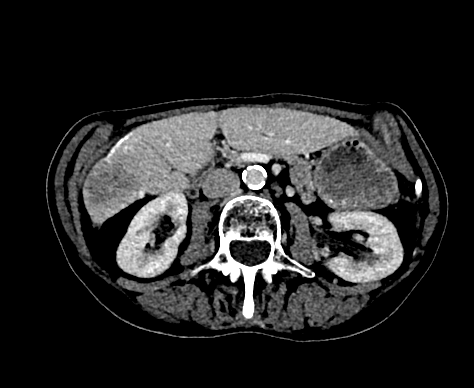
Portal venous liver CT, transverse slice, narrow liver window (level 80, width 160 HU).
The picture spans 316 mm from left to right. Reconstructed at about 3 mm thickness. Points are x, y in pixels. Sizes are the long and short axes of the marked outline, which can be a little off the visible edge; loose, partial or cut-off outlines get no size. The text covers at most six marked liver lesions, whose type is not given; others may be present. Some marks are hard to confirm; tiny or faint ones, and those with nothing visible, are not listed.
Findings: A hypoattenuating mass is seen in the right hepatic lobe; it measures about 40 by 31 mm on this slice. It is hypoattenuating to the liver parenchyma by about 20 HU (75 versus 95 HU).
Impression: Hypoattenuating mass in the right hepatic lobe, up to 4.0 cm here.